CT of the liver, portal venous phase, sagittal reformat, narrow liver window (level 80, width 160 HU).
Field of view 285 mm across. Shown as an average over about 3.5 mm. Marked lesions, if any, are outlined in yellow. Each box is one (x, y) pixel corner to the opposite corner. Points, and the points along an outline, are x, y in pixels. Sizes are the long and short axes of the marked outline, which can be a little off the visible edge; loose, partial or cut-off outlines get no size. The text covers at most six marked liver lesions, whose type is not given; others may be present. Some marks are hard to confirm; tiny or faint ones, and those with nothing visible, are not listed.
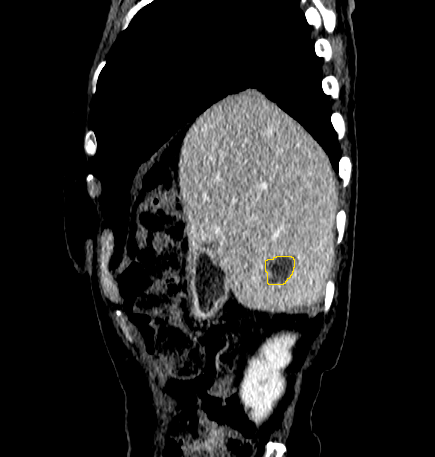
Findings: This plane shows a poorly enhancing, hypoattenuating lesion in the right hepatic lobe, toward the back, about 22 x 18 mm. It measures about 40 HU against about 100 HU in the liver around it.
Summary: Poorly enhancing, hypoattenuating lesion, 2.2 cm, in the right hepatic lobe.